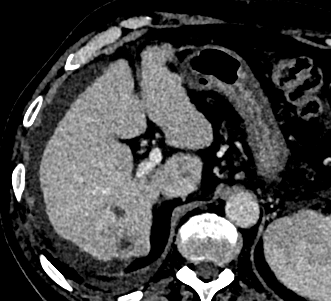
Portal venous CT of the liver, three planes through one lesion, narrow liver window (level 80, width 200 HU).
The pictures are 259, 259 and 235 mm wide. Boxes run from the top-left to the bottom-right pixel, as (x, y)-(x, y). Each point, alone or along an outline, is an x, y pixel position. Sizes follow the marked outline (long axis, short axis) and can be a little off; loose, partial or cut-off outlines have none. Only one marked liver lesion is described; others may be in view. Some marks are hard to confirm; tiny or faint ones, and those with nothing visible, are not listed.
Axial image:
There is a hypoattenuating, poorly enhancing lesion in the right liver lobe, toward the back. It is hypoattenuating to the liver parenchyma by about 40 HU (50 versus 90 HU). Location on the image: (121, 243).
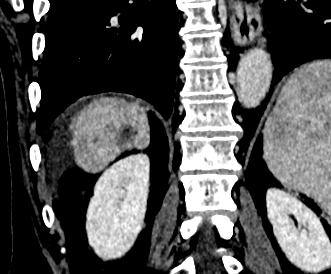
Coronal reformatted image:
2.1 x 1.8 cm. Outline: (121, 124) (129, 124) (131, 125) (133, 130) (137, 132) (132, 144) (128, 147) (125, 147) (124, 149) (120, 149) (113, 139) (114, 129) (118, 128).
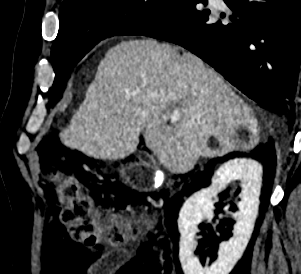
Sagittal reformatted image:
2.1 x 1.4 cm. Outline: (240, 124) (247, 125) (251, 137) (249, 144) (243, 149) (239, 149) (235, 144) (236, 128).
IMPRESSION: Hypoattenuating, poorly enhancing lesion in the right liver lobe.